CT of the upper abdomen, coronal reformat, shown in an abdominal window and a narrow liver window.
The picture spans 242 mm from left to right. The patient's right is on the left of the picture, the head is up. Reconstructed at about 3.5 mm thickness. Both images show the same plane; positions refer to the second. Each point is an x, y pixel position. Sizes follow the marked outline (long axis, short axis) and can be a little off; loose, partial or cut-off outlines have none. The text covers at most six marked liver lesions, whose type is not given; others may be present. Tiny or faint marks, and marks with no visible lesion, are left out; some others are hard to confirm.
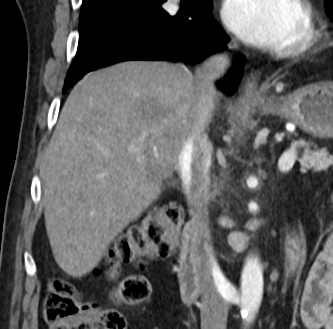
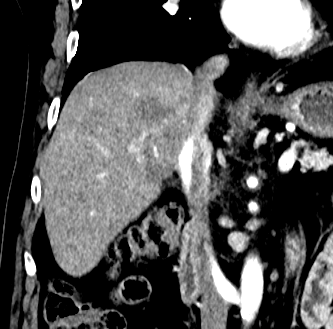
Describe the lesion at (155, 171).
Hypoattenuating lesion in the right liver lobe. It is hypoattenuating to the liver parenchyma by about 25 HU (45 versus 70 HU).
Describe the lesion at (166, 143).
Mildly hypoattenuating lesion mostly in the right hepatic lobe. Its attenuation is about 65 HU; the adjacent liver is about 75 HU.
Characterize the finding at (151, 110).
Oval hypoattenuating lesion in the right hepatic lobe, about 26 x 20 mm. It is hypoattenuating to the liver parenchyma by about 25 HU (50 versus 75 HU).